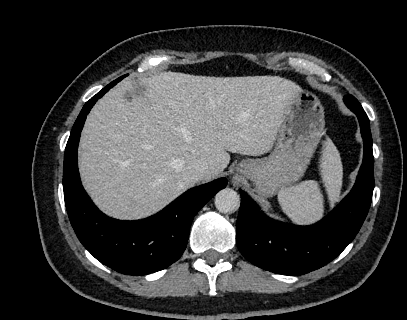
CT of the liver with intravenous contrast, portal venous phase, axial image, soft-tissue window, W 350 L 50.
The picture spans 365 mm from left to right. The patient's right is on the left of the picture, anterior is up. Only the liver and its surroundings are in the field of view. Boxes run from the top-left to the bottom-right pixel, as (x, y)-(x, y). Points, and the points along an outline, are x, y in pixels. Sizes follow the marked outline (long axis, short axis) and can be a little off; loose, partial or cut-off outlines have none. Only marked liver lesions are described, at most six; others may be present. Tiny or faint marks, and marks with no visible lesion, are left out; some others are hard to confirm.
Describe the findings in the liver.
There is a hypoattenuating, poorly enhancing lesion in the liver, measuring about 23 x 18 mm.
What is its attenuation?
It measures about 50 HU against about 90 HU in the liver around it.
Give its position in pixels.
Location on the image: (124, 80)-(147, 101).